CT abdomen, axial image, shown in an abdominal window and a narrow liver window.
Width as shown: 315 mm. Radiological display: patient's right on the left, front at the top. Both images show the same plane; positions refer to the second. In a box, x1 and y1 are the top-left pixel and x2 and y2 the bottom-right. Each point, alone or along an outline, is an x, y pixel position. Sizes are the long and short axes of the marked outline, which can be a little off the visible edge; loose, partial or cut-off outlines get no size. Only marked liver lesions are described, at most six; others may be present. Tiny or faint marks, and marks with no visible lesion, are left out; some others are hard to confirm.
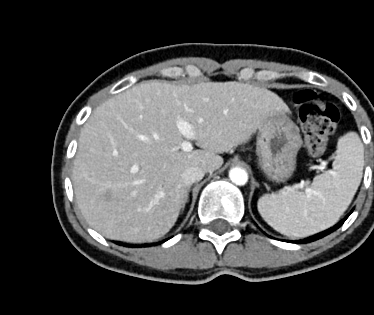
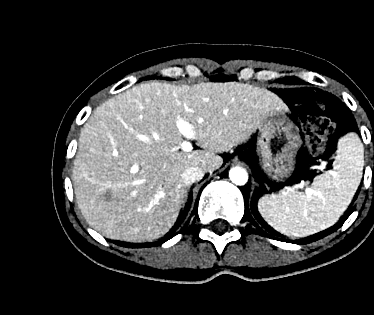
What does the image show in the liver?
There is a hypoattenuating lesion in the right hepatic lobe, posteriorly. This slice passes near its upper end.
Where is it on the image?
It lies at (108, 195).